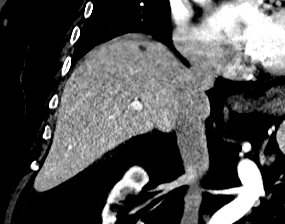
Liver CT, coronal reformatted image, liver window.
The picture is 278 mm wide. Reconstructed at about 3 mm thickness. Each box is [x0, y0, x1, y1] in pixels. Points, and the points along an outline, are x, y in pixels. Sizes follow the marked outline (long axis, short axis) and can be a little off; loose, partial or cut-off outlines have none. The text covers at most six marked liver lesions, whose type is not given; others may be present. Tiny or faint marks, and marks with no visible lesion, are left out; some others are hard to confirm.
- Findings: Hypoattenuating focal lesion in the right lobe, about 8 by 6 mm. At this size it is too small to characterize.
- Position: It lies within [139, 45, 146, 51].
- Impression: Hypoattenuating focal lesion in the right lobe, 8 mm on this plane.